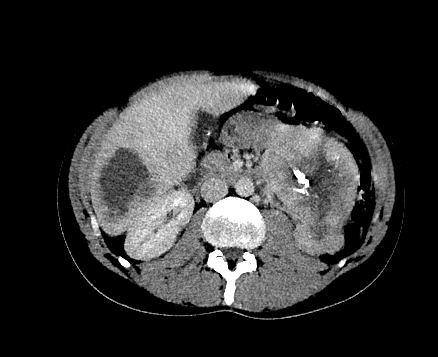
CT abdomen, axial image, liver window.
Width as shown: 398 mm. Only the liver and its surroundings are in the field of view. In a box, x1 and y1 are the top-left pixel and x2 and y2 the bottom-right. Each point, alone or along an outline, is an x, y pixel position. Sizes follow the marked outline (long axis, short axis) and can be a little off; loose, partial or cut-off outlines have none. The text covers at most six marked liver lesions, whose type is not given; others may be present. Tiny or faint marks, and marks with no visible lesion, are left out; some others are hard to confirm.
Hypoattenuating lesion in the right lobe, about 6.8 x 5.2 cm. It is hypoattenuating to the liver parenchyma by about 45 HU (30 versus 75 HU). Its outline runs through 119,148 129,149 137,154 147,170 150,182 153,187 153,192 149,197 136,201 123,216 114,221 109,221 105,218 103,210 99,202 97,193 98,178 99,171 105,161.